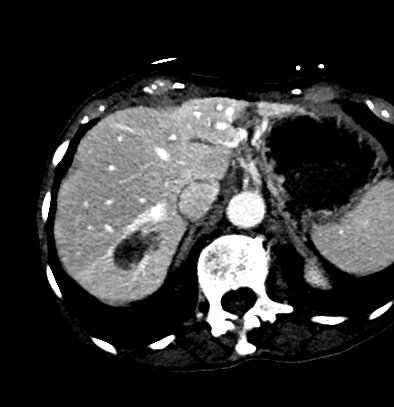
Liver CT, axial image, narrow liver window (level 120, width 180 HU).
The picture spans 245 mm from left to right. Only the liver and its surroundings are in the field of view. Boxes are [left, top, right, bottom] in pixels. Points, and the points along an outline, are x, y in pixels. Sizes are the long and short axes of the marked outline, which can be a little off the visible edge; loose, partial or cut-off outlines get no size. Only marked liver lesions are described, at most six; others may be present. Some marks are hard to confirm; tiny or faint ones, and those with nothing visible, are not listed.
Two focal liver lesions are marked on this slice. (1) 3.2 x 1.8 cm ovoid hypoattenuating mass in the right liver lobe, outline 134,232 139,232 143,235 155,233 158,238 158,245 156,248 150,249 133,267 119,267 113,258 115,246. (2) Ovoid hypoattenuating focal lesion, 1.8 x 1.0 cm, in the left liver lobe, outline 248,106 255,109 256,117 242,127 234,127 232,122 236,113. Lesion 1's attenuation is about 60 HU; the adjacent liver is about 145 HU. It is heterogeneous, ranging from about 35 to 95 HU.